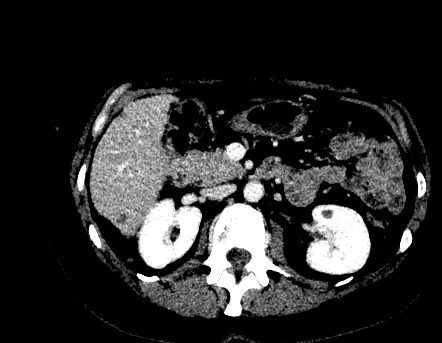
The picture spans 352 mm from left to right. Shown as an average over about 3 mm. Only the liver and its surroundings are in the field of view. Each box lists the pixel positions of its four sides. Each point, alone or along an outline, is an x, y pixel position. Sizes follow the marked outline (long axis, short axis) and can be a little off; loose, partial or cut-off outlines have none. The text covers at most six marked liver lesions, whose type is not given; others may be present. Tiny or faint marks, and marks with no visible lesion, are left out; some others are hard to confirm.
CT of the upper abdomen, portal venous phase, axial slice, narrow liver window (level 90, width 160 HU).
Hypoattenuating focal lesion in the right liver lobe, toward the back, about 9 x 7 mm. It is too small to characterize. Its bounding box is left=117, top=214, right=127, bottom=223.